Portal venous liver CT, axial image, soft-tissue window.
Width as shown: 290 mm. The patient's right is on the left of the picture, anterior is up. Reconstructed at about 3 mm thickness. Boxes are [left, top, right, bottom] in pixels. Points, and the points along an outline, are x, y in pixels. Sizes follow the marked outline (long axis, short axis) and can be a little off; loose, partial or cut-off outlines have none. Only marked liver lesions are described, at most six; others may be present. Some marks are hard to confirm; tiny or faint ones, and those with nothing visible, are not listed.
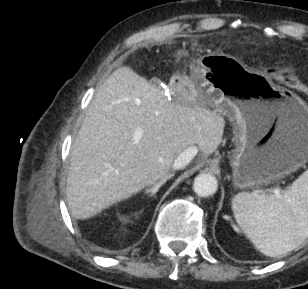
No marked lesion here. The liver measures about 105 HU.